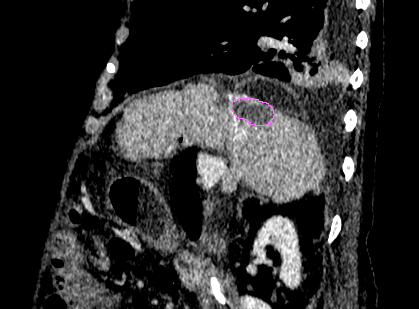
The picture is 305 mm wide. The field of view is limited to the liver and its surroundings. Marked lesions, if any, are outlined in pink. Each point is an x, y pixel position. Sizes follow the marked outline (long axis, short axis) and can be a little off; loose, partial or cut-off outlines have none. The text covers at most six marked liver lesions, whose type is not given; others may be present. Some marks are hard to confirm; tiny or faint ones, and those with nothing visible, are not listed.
Abdominal CT with intravenous contrast, portal venous phase, sagittal reformat, liver window.
On this image: There is an ovoid hypoattenuating, poorly enhancing lesion in the right liver lobe, measuring about 31 x 17 mm. It is hypoattenuating to the liver parenchyma by about 45 HU (55 versus 100 HU).
IMPRESSION: Ovoid hypoattenuating, poorly enhancing lesion in the right liver lobe, up to 3.1 cm here.